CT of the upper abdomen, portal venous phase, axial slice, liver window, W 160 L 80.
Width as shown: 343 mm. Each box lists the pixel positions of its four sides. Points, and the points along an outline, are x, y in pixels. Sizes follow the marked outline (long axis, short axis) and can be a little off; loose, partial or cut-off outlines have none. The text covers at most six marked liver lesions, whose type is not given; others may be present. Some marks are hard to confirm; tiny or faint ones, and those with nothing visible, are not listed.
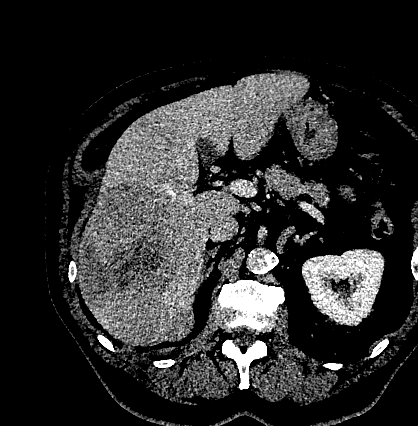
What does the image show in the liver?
There is a large mildly hypoattenuating mass lesion mainly in the right lobe.
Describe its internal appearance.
It is hypoattenuating to the liver parenchyma by about 10 HU (70 versus 80 HU).
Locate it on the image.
Location on the image: (137, 255).